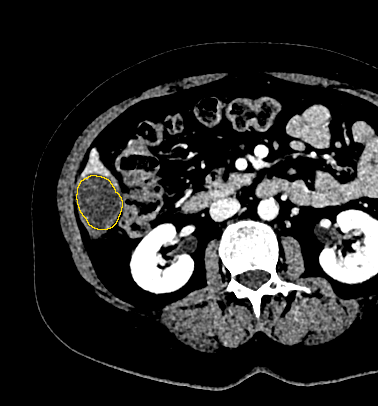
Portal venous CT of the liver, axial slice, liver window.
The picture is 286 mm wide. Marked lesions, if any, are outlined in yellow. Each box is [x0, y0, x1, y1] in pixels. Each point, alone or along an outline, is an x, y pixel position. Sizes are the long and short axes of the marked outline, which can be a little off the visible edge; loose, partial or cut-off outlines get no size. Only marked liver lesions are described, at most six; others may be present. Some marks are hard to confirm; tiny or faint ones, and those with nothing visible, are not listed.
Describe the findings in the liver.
Ovoid mass lesion in the right liver lobe, subcapsular, about 41 x 32 mm.